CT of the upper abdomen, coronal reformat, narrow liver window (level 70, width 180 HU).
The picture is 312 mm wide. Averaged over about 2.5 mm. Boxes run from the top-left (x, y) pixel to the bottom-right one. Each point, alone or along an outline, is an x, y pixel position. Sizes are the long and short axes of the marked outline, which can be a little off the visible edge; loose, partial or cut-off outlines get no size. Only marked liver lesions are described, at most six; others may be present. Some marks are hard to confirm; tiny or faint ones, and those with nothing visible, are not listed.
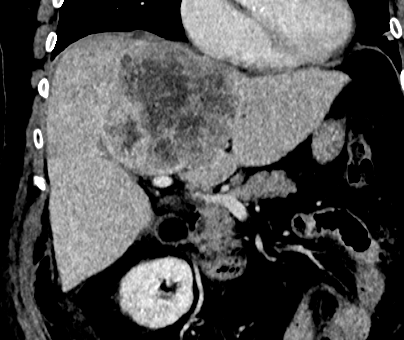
FINDINGS: Large lobulated hypoattenuating mass lesion in the liver. Its attenuation is about 50 HU; the adjacent liver is about 85 HU. It is heterogeneous, ranging from about 25 to 75 HU. It may consist of adjoining lesions. Location on the image: (186, 105).
Impression: Large lobulated hypoattenuating mass lesion in the liver.